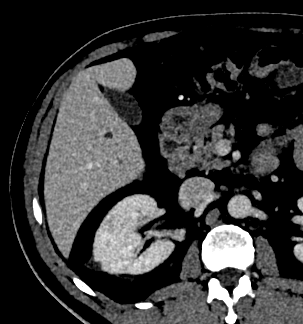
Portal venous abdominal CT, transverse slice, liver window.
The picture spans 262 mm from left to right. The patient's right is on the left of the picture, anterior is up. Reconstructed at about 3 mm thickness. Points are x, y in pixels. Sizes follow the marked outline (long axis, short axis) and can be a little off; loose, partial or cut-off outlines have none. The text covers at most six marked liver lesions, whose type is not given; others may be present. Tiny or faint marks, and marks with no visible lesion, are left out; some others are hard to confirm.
- Findings: There is a hypoattenuating focal lesion in the right lobe, measuring about 8 x 6 mm. At this size it is too small to characterize.
- Position: It lies at (107, 135).
- Impression: Hypoattenuating focal lesion in the right lobe, up to 8 mm here.